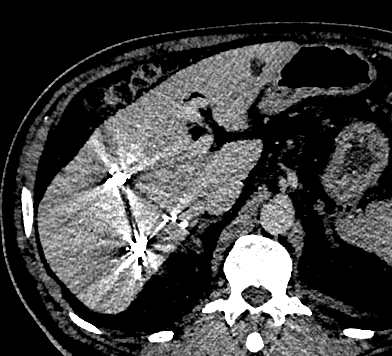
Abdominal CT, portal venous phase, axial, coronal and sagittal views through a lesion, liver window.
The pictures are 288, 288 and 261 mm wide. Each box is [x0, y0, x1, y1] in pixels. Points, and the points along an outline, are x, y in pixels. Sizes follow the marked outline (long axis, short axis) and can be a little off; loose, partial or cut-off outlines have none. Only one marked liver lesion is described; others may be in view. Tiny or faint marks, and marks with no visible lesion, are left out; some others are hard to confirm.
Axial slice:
This slice shows a round hypoattenuating lesion in the left lobe, about 1.4 x 1.2 cm. It is hypoattenuating to the liver parenchyma by about 80 HU (5 versus 85 HU). It is well defined. It lies within [250, 58, 264, 75].
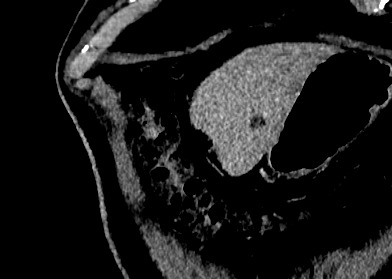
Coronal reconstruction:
1.2 x 1.2 cm. Its bounding box is [250, 114, 265, 128].
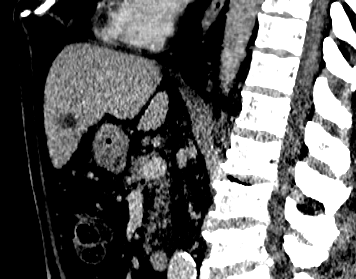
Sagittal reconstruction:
1.4 x 1.3 cm. Location on the image: [58, 113, 75, 128].
IMPRESSION: The lesion has a longest axial diameter of 14 mm over all slices, spans 12 mm from top to bottom and holds about 0.98 mL.